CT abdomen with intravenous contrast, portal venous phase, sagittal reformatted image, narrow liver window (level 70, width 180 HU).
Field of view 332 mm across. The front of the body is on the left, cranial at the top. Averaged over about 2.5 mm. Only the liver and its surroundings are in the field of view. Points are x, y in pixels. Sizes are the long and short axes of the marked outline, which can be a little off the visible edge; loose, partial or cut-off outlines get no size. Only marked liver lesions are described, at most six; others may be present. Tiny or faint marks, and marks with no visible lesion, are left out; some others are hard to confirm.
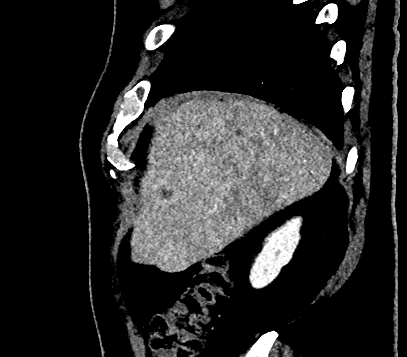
Description: Two focal liver lesions are marked on this plane. (1) 1.1 x 1.0 cm rounded hypoattenuating lesion in the right lobe, at (166, 193). (2) 0.5 cm hypoattenuating focal lesion in the right lobe, at (238, 132). At this size, lesion 2 is too small to characterize. Lesion 1's attenuation is about 40 HU; the adjacent liver is about 85 HU.
Impression: Two liver lesions in the right lobe, the largest 1.1 cm on this plane.